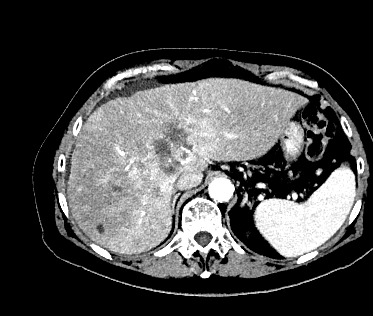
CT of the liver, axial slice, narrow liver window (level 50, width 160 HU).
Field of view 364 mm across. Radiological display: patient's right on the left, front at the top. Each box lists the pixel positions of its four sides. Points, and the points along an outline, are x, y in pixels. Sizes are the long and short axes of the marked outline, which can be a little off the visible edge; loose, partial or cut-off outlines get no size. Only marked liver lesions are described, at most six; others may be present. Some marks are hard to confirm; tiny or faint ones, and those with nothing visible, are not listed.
Findings: This slice shows four marked areas, which belong to two liver lesions. (1a) Hypoattenuating part in the liver, at (169, 149). It is larger on the slices above. (2) 9 mm hypoattenuating focal lesion in the right liver lobe, outline (99, 224) (101, 224) (104, 228) (102, 232) (99, 232) (97, 230) (97, 226). (1b) Hypoattenuating part in the right lobe, at (140, 165). This slice passes near its lower end. (1c) Hypoattenuating part in the right lobe, at (156, 190). This slice passes near its lower end. Lesion 2 is too small to characterize. Part 1a's attenuation is about 55 HU; the adjacent liver is about 90 HU. Its attenuation is heterogeneous, from about 30 to 90 HU.
Impression: Multiple liver lesions. All are hypoattenuating to the liver.